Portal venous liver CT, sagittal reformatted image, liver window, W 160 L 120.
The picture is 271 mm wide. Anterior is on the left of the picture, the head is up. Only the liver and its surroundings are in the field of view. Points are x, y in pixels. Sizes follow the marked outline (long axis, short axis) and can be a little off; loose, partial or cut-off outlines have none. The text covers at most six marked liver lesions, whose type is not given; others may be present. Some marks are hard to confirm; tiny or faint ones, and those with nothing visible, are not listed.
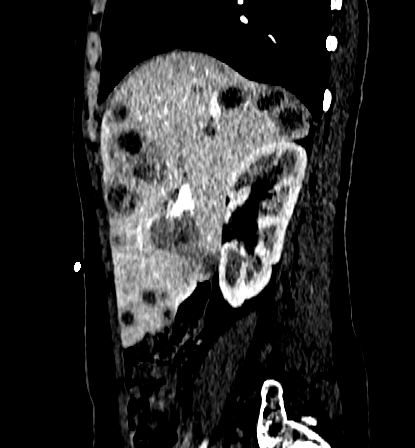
Description: This plane shows at least ten marked areas, which belong to at least eight liver lesions. (1) Hypoattenuating lesion in the right hepatic lobe, 53 x 29 mm overall, at (180, 235). (2a) Hypoattenuating part in the liver, at (141, 158). (3) Hypoattenuating mass lesion mostly in the right hepatic lobe, subcapsular, 37 x 20 mm overall, at (290, 118). (2b) Rounded hypoattenuating part, 23 x 20 mm, in the liver, at (121, 200). (4) Poorly enhancing, hypoattenuating lesion, 18 x 15 mm, in the right liver lobe, at (232, 97). (2c) 14 x 12 mm round hypoattenuating part in the liver, at (120, 114). Lesion 1 measures about 95 HU against about 145 HU in the liver around it. It shows heterogeneous contrast enhancement, from about 65 to 120 HU. It could be a cluster of lesions or two adjacent lesions that have merged.
Summary: Multiple liver lesions. All are hypoattenuating to the liver.